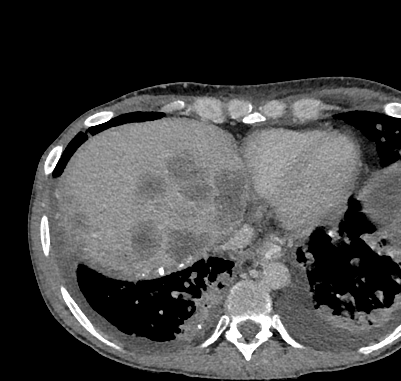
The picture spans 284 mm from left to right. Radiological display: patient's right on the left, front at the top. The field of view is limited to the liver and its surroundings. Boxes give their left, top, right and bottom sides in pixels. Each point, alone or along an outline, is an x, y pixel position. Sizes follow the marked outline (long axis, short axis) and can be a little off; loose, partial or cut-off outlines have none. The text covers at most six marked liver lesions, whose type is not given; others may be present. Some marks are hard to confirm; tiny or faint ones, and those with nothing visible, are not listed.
Portal venous abdominal CT, axial image, soft-tissue window.
- Findings: There are four marked areas on this slice; they are parts of two liver lesions. (1a) Hypoattenuating, poorly enhancing part in the liver, 68 by 48 mm overall, outline (184, 151) (198, 158) (211, 173) (233, 168) (241, 168) (248, 172) (252, 183) (251, 195) (241, 220) (232, 228) (223, 230) (216, 225) (211, 220) (211, 209) (208, 206) (201, 208) (193, 218) (181, 216) (181, 211) (189, 201) (180, 186) (167, 177) (167, 161). (1b) Poorly enhancing, hypoattenuating part mostly in the right hepatic lobe, 64 by 28 mm overall, outline (142, 220) (150, 221) (163, 238) (165, 238) (173, 229) (188, 228) (195, 232) (207, 234) (209, 237) (209, 244) (198, 255) (180, 263) (174, 261) (169, 256) (166, 248) (163, 245) (150, 258) (146, 260) (122, 260) (121, 255) (128, 250) (130, 245) (132, 228) (136, 223). (1c) Round hypoattenuating, poorly enhancing part, 23 by 20 mm, mostly in the right hepatic lobe, outline (143, 173) (159, 175) (166, 179) (165, 190) (161, 195) (154, 198) (144, 198) (137, 193) (137, 182) (140, 175). (2) Hypoattenuating lesion in the right hepatic lobe, at (77, 220). It is larger on the slices below.
- Appearance: Part 1a is hypoattenuating to the liver parenchyma by about 40 HU (45 versus 85 HU). It could be a cluster of lesions or two adjacent lesions that have merged.
- Impression: Multiple liver lesions, up to 6.8 cm here. All are hypoattenuating to the liver.